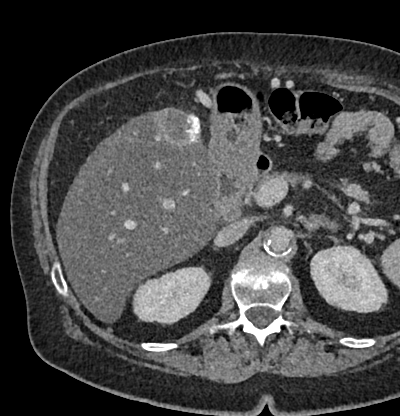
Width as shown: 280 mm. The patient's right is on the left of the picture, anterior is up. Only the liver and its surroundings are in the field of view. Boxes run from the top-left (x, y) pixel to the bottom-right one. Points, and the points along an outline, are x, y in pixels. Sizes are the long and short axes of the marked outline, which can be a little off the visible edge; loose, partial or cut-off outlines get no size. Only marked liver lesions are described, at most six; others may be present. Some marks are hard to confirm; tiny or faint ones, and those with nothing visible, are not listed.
CT of the upper abdomen, axial image, soft-tissue window, W 400 L 50.
FINDINGS: Focal lesion in the liver, subcapsular. It is heterogeneous, ranging from about 15 to 120 HU. It lies at (178, 126).
Summary: Focal lesion in the liver on this slice.